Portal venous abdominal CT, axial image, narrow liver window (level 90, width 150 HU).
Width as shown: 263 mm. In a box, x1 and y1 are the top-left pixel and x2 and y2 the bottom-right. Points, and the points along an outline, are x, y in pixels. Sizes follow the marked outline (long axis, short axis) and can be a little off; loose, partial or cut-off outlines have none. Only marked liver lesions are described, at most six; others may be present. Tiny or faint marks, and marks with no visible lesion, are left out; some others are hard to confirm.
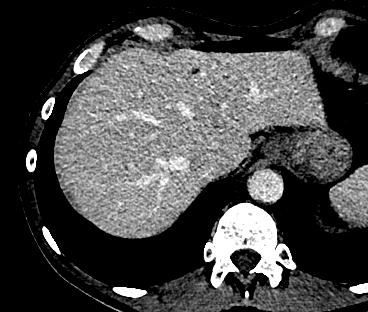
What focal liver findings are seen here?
A hypoattenuating lesion is seen in the liver; it measures about 6 mm on this slice. At this size it is too small to characterize.
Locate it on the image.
Location on the image: x1=191 y1=68 x2=199 y2=73.